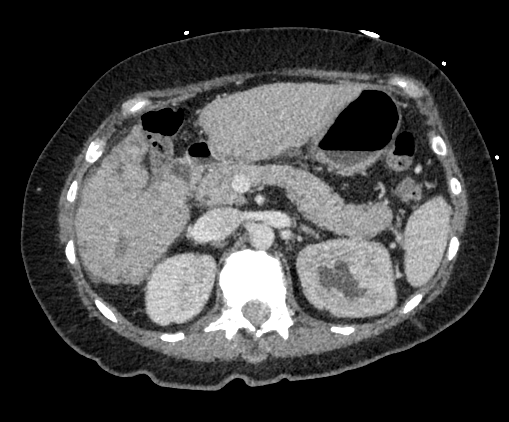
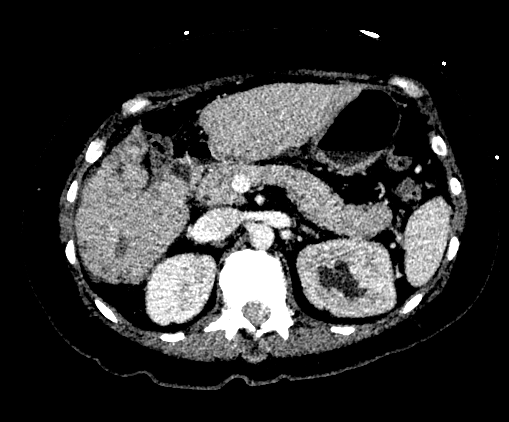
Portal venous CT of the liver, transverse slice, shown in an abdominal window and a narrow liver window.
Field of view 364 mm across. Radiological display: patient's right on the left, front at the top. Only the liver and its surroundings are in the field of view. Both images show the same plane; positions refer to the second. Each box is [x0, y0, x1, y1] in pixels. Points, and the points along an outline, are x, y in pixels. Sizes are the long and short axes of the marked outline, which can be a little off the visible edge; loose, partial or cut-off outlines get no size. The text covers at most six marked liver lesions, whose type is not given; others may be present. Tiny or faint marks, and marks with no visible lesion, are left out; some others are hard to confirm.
At least three marked liver lesions are seen on this slice. (1) 14 by 10 mm oval poorly enhancing, hypoattenuating lesion in the right liver lobe, within [115, 237, 128, 256]. (2) Hypoattenuating lesion, in the right hepatic lobe, at (119, 171). (3) Hypoattenuating lesion in the right lobe, toward the back, at (104, 270). Lesion 1 is hypoattenuating to the liver parenchyma by about 50 HU (45 versus 95 HU).